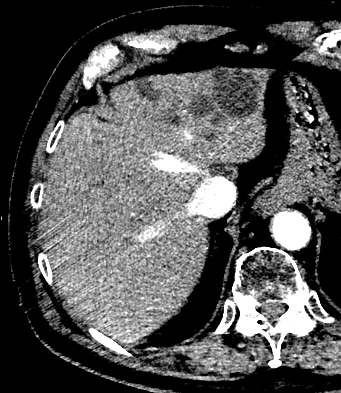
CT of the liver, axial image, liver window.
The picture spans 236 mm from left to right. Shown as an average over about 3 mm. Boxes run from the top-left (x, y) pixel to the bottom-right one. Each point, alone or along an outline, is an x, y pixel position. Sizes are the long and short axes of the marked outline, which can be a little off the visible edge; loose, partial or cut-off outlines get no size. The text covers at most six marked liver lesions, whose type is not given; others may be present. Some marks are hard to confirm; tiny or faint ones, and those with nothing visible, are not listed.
{"findings": "This slice shows three marked areas, which belong to two liver lesions. (1a) Hypoattenuating part, 48 x 37 mm overall, mainly in the left lobe, within (192, 69) to (257, 123). (2) Oval hypoattenuating focal lesion, 16 x 12 mm, in the liver, within (136, 79) to (156, 98). (1b) Hypoattenuating part, 9 x 7 mm, in the liver, within (167, 114) to (179, 123).", "appearance": "Part 1a is hypoattenuating to the liver parenchyma by about 35 HU (10 versus 45 HU). Its outline is notched, as when neighboring lesions touch.", "impression": "Multiple liver lesions, up to 4.8 cm here. All are hypoattenuating to the liver."}